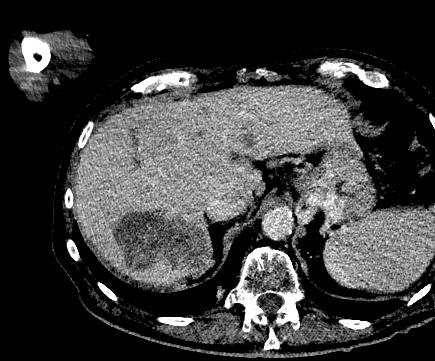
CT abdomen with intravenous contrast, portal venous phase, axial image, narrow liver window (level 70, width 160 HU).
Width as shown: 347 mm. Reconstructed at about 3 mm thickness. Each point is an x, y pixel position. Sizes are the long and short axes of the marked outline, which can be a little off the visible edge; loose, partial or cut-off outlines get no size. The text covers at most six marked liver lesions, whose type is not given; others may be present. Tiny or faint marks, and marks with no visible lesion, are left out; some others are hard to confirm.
There is an ovoid hypoattenuating, poorly enhancing lesion in the right lobe, measuring about 79 by 49 mm. It measures about 45 HU against about 80 HU in the liver around it.